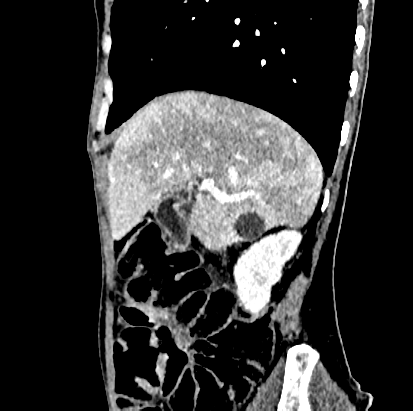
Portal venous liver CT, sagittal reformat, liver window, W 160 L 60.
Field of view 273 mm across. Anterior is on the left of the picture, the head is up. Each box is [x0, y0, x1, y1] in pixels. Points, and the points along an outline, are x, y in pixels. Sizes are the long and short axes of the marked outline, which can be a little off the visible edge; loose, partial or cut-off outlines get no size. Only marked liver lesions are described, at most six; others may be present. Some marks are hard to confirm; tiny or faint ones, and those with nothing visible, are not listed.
On this image: Rounded hypoattenuating focal lesion in the right liver lobe, about 20 by 18 mm. It measures about 25 HU against about 100 HU in the liver around it. Its margin is well defined. Its outline runs through 245,212 255,212 263,220 263,229 256,237 242,237 235,231 235,221 239,215 244,214.
Conclusion: Rounded hypoattenuating focal lesion, 2.0 cm, in the right liver lobe.